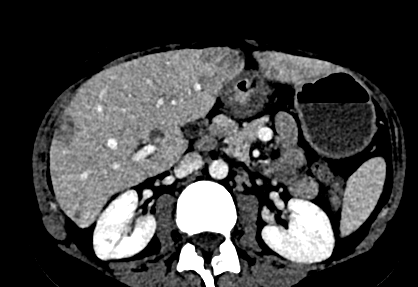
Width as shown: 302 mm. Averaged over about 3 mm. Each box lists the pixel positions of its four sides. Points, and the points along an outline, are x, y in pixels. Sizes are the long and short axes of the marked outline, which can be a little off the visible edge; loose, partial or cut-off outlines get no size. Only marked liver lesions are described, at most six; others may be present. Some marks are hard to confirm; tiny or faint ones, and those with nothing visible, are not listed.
CT of the upper abdomen with intravenous contrast, portal venous phase, axial image, narrow liver window (level 90, width 160 HU).
At least four marked liver lesions are seen on this slice. (1) 25 x 13 mm oval hypoattenuating focal lesion in the left lobe, subcapsular, within left=203, top=49, right=236, bottom=68. (2) Hypoattenuating focal lesion, 20 x 15 mm, in the right liver lobe, within left=54, top=117, right=74, bottom=143. (3) 11 x 9 mm poorly enhancing, hypoattenuating focal lesion in the liver, within left=150, top=129, right=164, bottom=140. (4) 7 mm hypoattenuating lesion in the right lobe, toward the back, within left=73, top=210, right=81, bottom=218. At this size, lesion 4 is too small to characterize. Lesion 1 measures about 80 HU against about 100 HU in the liver around it.